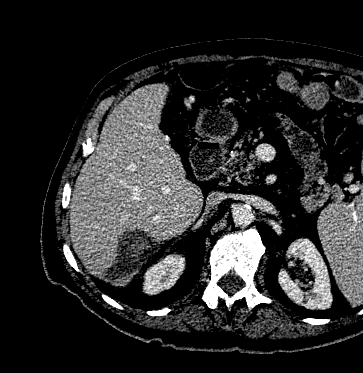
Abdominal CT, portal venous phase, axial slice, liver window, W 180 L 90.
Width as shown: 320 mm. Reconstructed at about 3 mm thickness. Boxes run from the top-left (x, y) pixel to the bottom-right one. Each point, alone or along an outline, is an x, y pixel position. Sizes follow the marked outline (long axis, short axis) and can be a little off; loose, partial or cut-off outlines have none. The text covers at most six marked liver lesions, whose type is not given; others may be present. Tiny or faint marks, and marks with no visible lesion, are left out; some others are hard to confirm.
{"findings": "There is a hypoattenuating mass in the right lobe, posteriorly.", "appearance": "It measures about 35 HU against about 95 HU in the liver around it. It is well defined.", "position": "(133, 245).", "impression": "Hypoattenuating mass in the right lobe on this slice."}